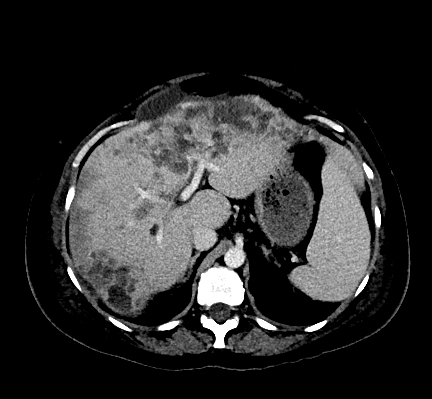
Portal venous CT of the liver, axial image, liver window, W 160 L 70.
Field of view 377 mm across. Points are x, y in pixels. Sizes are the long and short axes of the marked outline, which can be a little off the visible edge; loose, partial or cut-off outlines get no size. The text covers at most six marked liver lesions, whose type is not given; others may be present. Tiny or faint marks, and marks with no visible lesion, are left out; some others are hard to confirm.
{"findings": "There are at least seven marked areas on this slice; they are parts of at least three liver lesions. (1a) Large hypoattenuating part mainly in the left lobe, at (167, 139). (1b) 60 by 36 mm poorly enhancing, hypoattenuating part in the right hepatic lobe, toward the back, at (102, 275). (1c) Hypoattenuating, poorly enhancing part, 23 by 12 mm, in the left lobe, at (221, 148). (1d) 18 by 12 mm oval hypoattenuating part in the right liver lobe, at (144, 209). (2) 10 by 7 mm ovoid hypoattenuating lesion in the right hepatic lobe, at (154, 230). (1e) 8 by 5 mm hypoattenuating part in the right lobe, at (118, 152).", "appearance": "Part 1a is hypoattenuating to the liver parenchyma by about 30 HU (50 versus 80 HU). It could be a cluster of lesions or two adjacent lesions that have merged.", "impression": "Multiple liver lesions in both lobes. All are hypoattenuating to the liver."}